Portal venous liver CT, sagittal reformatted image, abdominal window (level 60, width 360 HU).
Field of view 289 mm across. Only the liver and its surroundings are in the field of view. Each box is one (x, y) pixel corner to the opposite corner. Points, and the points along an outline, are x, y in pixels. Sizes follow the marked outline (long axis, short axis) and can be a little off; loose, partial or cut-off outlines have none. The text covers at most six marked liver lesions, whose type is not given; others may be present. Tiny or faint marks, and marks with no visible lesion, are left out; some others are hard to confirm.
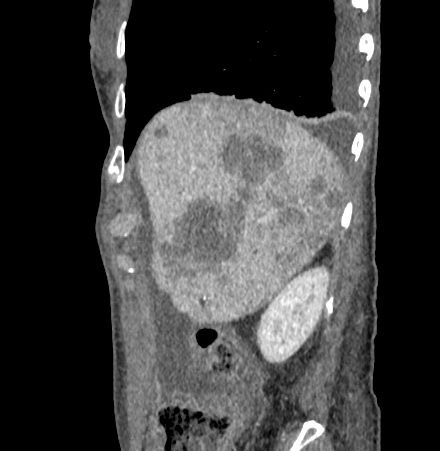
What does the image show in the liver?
This plane shows six marked areas that join into one lesion outside it. (1a) Hypoattenuating part in the right hepatic lobe, 109 x 46 mm overall, outline 233,134 258,134 274,143 282,151 282,164 255,187 246,203 246,225 235,257 215,273 175,276 163,266 159,247 174,234 186,204 196,198 225,204 237,194 240,181 224,170 219,156 221,146. (1b) Lobulated hypoattenuating, poorly enhancing part, 27 x 13 mm overall, in the right hepatic lobe, posteriorly, outline 316,177 324,178 327,190 337,190 343,195 345,203 342,209 329,208 325,202 324,193 312,193 311,183. (1c) 20 x 18 mm round hypoattenuating part in the right hepatic lobe, toward the back, within (278, 204) to (305, 228). (1d) 13 x 7 mm oval hypoattenuating part in the right hepatic lobe, posteriorly, within (277, 253) to (295, 263). (1e) 10 x 9 mm rounded hypoattenuating, poorly enhancing part in the right hepatic lobe, toward the front, within (154, 125) to (166, 138). (1f) Hypoattenuating part in the right lobe, at (225, 281).
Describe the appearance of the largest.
Part 1a measures about 55 HU against about 115 HU in the liver around it. It enhances only in part, measuring from about 25 to 85 HU. It could be a cluster of lesions or two adjacent lesions that have merged.